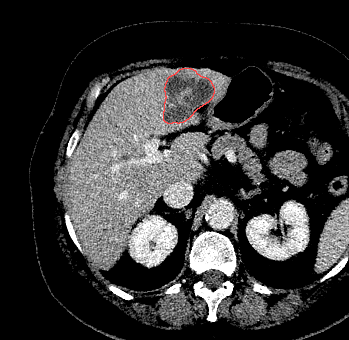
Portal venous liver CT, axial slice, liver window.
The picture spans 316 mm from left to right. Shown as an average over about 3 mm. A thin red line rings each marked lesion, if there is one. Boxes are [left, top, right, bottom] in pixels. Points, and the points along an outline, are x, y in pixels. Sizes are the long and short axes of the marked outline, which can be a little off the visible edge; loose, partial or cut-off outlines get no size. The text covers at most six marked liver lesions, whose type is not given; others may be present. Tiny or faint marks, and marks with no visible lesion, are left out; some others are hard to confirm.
A poorly enhancing, hypoattenuating lesion is seen in the left liver lobe, subcapsular; it measures about 54 by 38 mm on this slice. It is hypoattenuating to the liver parenchyma by about 40 HU (35 versus 75 HU).